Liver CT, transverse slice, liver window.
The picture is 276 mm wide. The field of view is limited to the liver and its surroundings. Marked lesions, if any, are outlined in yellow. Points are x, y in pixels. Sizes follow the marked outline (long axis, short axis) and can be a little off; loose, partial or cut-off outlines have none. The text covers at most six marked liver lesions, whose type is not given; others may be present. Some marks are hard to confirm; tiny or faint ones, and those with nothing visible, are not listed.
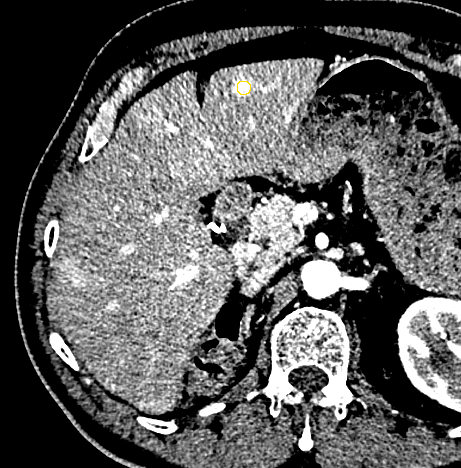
Description: Markedly hyperattenuating focal lesion in the left liver lobe, about 8 mm. It is too small to characterize.
Summary: Markedly hyperattenuating focal lesion in the left liver lobe, up to 8 mm here.